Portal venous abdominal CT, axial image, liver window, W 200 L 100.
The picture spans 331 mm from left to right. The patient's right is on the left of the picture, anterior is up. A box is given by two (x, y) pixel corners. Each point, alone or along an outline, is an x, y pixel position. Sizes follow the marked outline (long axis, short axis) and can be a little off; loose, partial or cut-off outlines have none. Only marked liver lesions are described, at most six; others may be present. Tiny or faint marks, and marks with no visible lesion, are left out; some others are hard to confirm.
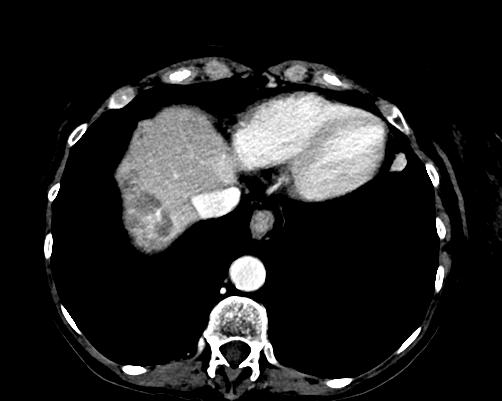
A mildly hypoattenuating mass is seen in the liver. It is larger on the slices below. It measures about 110 HU against about 125 HU in the liver around it. It shows heterogeneous contrast enhancement, from about 85 to 155 HU. Position: (145, 215).